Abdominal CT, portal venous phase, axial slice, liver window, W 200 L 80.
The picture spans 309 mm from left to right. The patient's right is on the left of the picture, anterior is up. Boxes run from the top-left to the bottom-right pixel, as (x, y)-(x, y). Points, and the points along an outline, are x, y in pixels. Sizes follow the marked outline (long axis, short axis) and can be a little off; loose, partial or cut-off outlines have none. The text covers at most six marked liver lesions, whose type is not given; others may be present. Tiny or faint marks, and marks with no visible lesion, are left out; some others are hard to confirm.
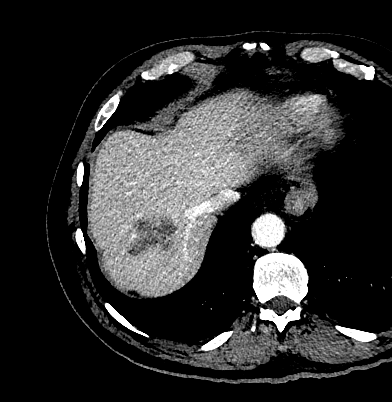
{"findings": "There is a hypoattenuating lesion in the right hepatic lobe, measuring about 4.2 x 2.9 cm overall.", "appearance": "It measures about 60 HU against about 110 HU in the liver around it. It may consist of adjoining lesions.", "position": "(145, 218) (165, 218) (169, 219) (173, 223) (176, 228) (171, 237) (170, 245) (165, 249) (157, 246) (150, 247) (139, 254) (131, 254) (128, 251) (129, 248) (138, 237) (138, 232) (135, 227) (135, 224) (139, 220).", "impression": "Hypoattenuating lesion, 4.2 cm, in the right hepatic lobe."}